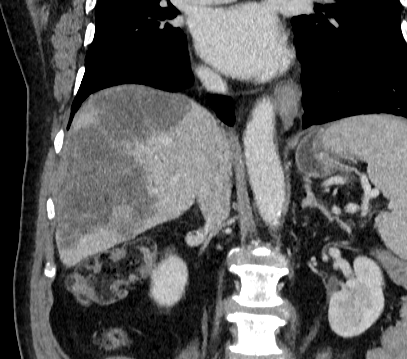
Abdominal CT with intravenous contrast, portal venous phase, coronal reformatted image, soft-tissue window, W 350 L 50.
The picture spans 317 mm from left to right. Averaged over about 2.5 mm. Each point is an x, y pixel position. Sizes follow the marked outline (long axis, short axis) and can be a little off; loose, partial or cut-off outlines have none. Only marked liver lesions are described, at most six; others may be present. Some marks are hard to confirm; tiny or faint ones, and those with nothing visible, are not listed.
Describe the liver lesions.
Hypoattenuating mass lesion in the right hepatic lobe, subcapsular, about 151 x 90 mm overall.
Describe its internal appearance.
It is hypoattenuating to the liver parenchyma by about 65 HU (30 versus 95 HU). It could be a cluster of lesions or two adjacent lesions that have merged.